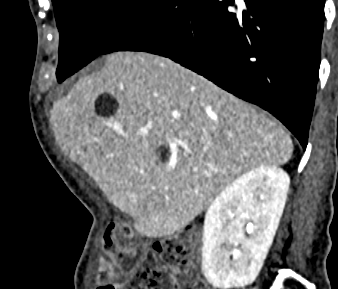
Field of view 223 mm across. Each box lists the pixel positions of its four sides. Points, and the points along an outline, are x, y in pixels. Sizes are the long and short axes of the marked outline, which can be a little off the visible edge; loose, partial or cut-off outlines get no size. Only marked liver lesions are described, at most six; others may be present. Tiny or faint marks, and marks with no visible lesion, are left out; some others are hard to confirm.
Portal venous liver CT, sagittal reconstruction, liver window, W 200 L 100.
On this image: Two marked liver lesions are seen on this plane. (1) 17 x 16 mm round hypoattenuating lesion in the liver, within left=95, top=92, right=117, bottom=117. (2) 11 x 9 mm ovoid hypoattenuating, poorly enhancing focal lesion in the right liver lobe, within left=158, top=145, right=170, bottom=161. Lesion 1's attenuation is about 30 HU; the adjacent liver is about 120 HU. Its margin is well defined.
Summary: Multiple liver lesions, up to 1.7 cm here.